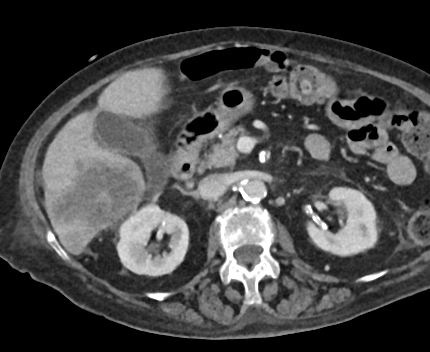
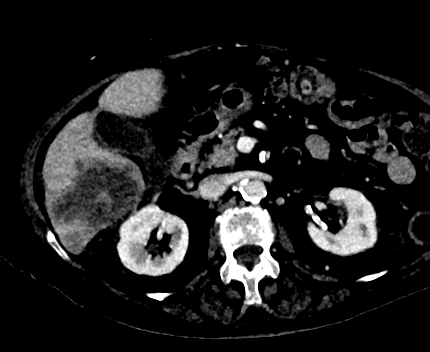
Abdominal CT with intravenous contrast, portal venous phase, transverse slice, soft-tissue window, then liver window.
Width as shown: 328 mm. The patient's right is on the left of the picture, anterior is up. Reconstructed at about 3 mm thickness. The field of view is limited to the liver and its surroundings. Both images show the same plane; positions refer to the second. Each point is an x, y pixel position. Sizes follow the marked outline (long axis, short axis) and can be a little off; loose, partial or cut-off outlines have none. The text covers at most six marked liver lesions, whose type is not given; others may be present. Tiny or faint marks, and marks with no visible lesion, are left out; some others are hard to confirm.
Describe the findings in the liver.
A large hypoattenuating mass lesion is seen in the right liver lobe. It is larger on the slices above.
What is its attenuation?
Its attenuation is about 50 HU; the adjacent liver is about 110 HU. It is partially enhancing, ranging from about 30 to 85 HU.
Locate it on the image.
Position: (100, 191).